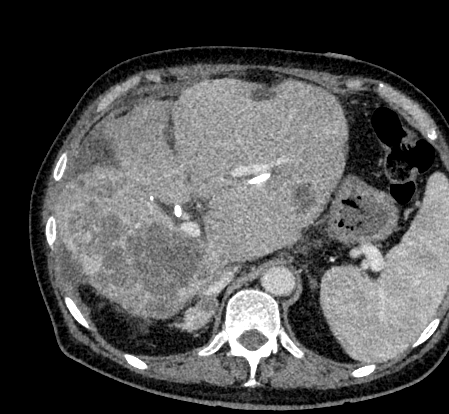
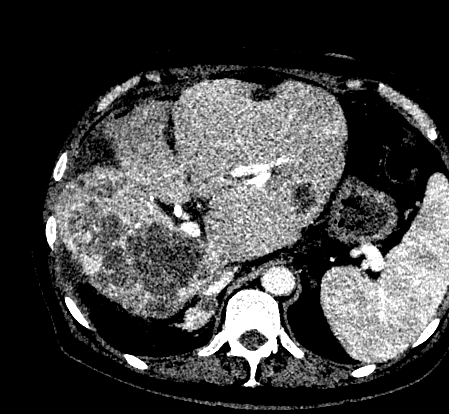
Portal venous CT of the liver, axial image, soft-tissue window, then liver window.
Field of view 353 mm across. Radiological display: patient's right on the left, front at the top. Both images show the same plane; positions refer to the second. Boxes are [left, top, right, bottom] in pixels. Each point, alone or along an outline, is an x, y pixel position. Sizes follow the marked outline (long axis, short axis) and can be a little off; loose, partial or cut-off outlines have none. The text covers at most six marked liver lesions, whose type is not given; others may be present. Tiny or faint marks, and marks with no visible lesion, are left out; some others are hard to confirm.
Findings: This slice shows at least four marked liver lesions. (1) Large hypoattenuating mass, mainly in the right lobe, at (146, 266). (2) 25 x 21 mm poorly enhancing, hypoattenuating focal lesion in the left lobe, within [291, 183, 315, 213]. (3) 20 x 13 mm ovoid hypoattenuating lesion in the left hepatic lobe, subcapsular, within [251, 85, 275, 101]. (4) 5 mm hypoattenuating focal lesion in the right liver lobe, within [78, 180, 83, 186]. At this size, lesion 4 is too small to characterize. Lesion 1 is hypoattenuating to the liver parenchyma by about 30 HU (65 versus 95 HU). It enhances only in part, measuring from about 35 to 115 HU.
IMPRESSION: Multiple liver lesions in both lobes. All are hypoattenuating to the liver.